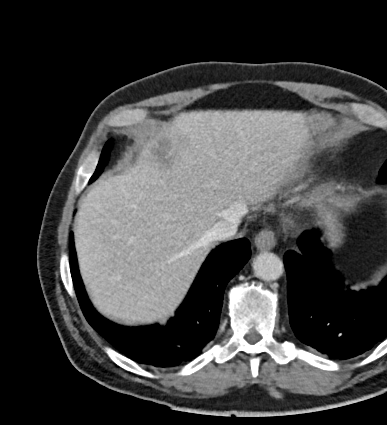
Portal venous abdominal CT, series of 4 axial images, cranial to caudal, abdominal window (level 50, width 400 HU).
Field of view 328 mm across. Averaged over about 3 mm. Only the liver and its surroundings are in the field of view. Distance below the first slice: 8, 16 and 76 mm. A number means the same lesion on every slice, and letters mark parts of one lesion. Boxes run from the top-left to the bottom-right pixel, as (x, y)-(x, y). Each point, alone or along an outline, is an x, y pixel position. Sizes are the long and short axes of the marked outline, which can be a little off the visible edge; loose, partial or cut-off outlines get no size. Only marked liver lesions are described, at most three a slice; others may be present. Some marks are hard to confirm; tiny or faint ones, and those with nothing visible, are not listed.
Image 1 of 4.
(1) A round hypoattenuating lesion is seen in the liver. It is larger on the slices below. It measures about 70 HU against about 105 HU in the liver around it. Position: (163, 150).
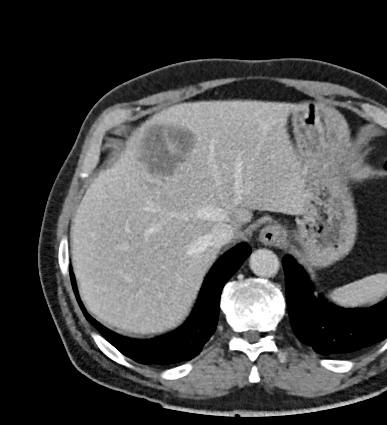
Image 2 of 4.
(1) Hypoattenuating, poorly enhancing lesion in the liver, about 5.3 x 4.7 cm. Its attenuation is about 45 HU; the adjacent liver is about 110 HU. Location on the image: (137, 123)-(195, 175).
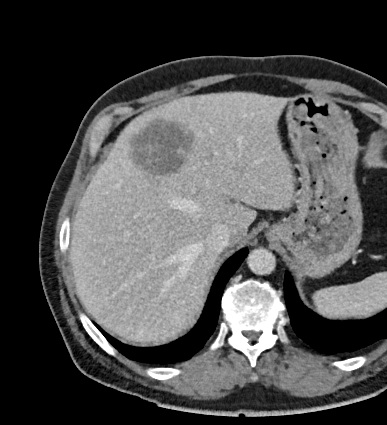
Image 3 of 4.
(1) There is a round poorly enhancing, hypoattenuating mass lesion in the liver, measuring about 5.7 x 4.9 cm. It is hypoattenuating to the liver parenchyma by about 65 HU (45 versus 110 HU). It lies within (130, 119)-(194, 175).
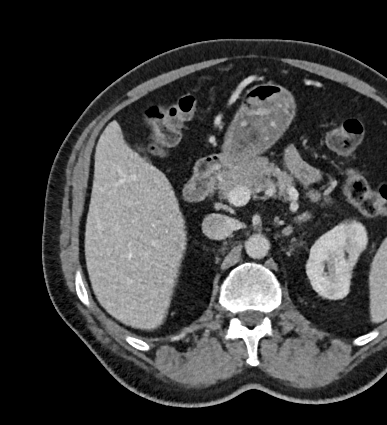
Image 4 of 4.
(2) There is a hypoattenuating lesion in the right hepatic lobe. This slice passes near its lower end. Position: (177, 245).
Summary: These slices show two marked liver lesions. The largest spans 57 mm transverse, 50 mm anteroposterior and 49 mm craniocaudal, volume about 66 mL.